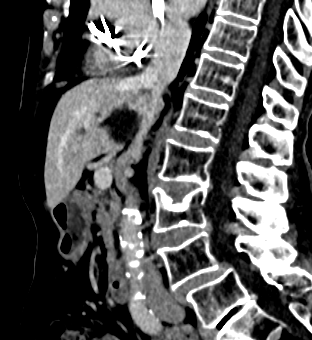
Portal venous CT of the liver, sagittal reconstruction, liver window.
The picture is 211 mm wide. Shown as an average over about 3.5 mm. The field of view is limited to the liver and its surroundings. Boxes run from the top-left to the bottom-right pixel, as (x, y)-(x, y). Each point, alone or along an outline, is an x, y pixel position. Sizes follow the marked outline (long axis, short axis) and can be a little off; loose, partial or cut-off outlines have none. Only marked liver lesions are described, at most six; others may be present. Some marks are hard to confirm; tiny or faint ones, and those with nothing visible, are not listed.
On this image: This plane shows a hypoattenuating focal lesion in the liver, about 25 by 21 mm. It measures about 10 HU against about 115 HU in the liver around it. Its edge follows (122, 107) (135, 111) (138, 117) (137, 128) (129, 140) (125, 143) (119, 143) (118, 141) (114, 140) (110, 134) (107, 122) (111, 112).
IMPRESSION: Hypoattenuating focal lesion, 2.5 cm, in the liver.